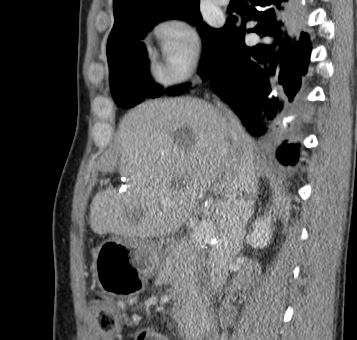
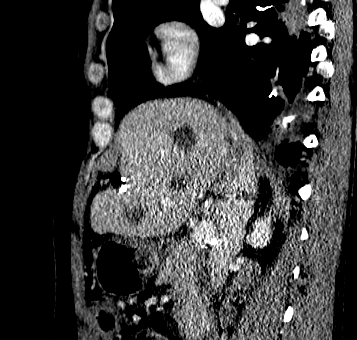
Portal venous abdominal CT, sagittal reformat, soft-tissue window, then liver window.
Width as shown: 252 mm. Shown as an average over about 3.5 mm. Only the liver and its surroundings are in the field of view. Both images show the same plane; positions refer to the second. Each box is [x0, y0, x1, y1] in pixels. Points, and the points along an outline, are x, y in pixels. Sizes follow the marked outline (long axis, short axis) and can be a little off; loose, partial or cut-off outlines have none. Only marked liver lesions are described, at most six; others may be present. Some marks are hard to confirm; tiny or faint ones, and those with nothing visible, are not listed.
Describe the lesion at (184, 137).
Round poorly enhancing, hypoattenuating focal lesion in the liver, about 20 x 17 mm. Its attenuation is about 40 HU; the adjacent liver is about 90 HU.
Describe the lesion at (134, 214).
Hypoattenuating, poorly enhancing lesion in the liver, about 15 x 14 mm. It is hypoattenuating to the liver parenchyma by about 40 HU (50 versus 90 HU).
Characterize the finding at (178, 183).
Oval poorly enhancing, hypoattenuating lesion in the liver, about 15 x 11 mm. It measures about 40 HU against about 90 HU in the liver around it.